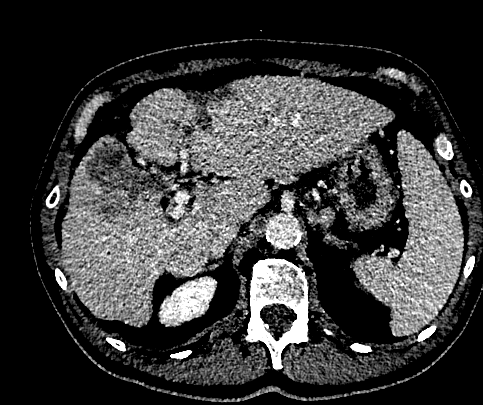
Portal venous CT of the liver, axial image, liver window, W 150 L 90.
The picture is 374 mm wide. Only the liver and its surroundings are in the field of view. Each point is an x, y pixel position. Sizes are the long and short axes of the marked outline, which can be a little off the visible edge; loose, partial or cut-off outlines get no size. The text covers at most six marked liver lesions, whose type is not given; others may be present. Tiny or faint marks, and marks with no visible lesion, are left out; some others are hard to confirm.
FINDINGS: This slice shows a lobulated hypoattenuating, poorly enhancing mass lesion in the right hepatic lobe, subcapsular, about 6.6 x 4.8 cm overall. It is hypoattenuating to the liver parenchyma by about 30 HU (60 versus 90 HU). It may consist of adjoining lesions.
Summary: Lobulated hypoattenuating, poorly enhancing mass lesion in the right hepatic lobe, up to 6.6 cm here.